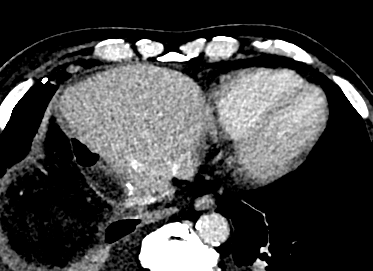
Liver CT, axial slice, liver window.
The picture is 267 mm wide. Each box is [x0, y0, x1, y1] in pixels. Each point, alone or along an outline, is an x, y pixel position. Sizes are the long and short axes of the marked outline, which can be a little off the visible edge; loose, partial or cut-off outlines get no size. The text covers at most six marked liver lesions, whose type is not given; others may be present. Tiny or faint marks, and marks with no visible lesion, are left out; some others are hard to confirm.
FINDINGS: No liver lesion is outlined on this slice.